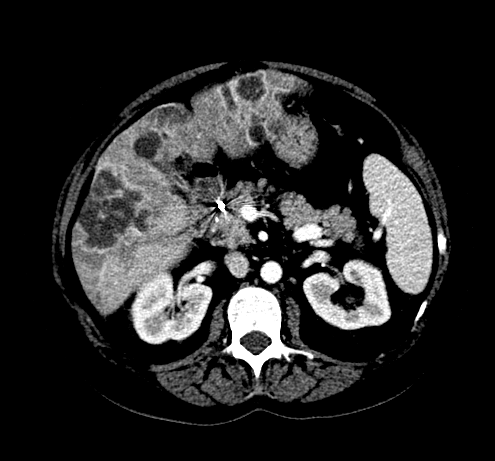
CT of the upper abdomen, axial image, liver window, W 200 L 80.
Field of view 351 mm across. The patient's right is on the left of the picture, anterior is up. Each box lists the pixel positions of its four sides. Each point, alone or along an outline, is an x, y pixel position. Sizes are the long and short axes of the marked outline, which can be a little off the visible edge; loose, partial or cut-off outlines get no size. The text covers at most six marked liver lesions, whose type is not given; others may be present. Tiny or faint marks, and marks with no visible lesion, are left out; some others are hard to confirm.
FINDINGS: There are at least eight marked areas on this slice; they are parts of at least three liver lesions. (1) Hypoattenuating mass, 6.6 x 5.3 cm, in the right lobe, subcapsular, outline (101, 170) (110, 171) (127, 189) (138, 192) (141, 195) (142, 202) (154, 211) (147, 229) (136, 232) (131, 238) (132, 250) (130, 257) (127, 259) (120, 256) (119, 244) (103, 248) (88, 247) (84, 242) (84, 234) (78, 223) (78, 216) (93, 180). (2a) Hypoattenuating part in the left liver lobe, abutting the liver capsule, at (252, 88). (2b) 2.7 x 1.8 cm ovoid hypoattenuating part in the liver, outline (173, 102) (181, 103) (190, 112) (191, 118) (183, 125) (168, 126) (159, 124) (154, 117) (154, 112) (159, 107). (2c) Round hypoattenuating part, 2.2 x 1.8 cm, in the liver, outline (148, 132) (155, 132) (161, 140) (160, 148) (155, 156) (150, 159) (136, 155) (133, 148) (136, 139). (3) Hypoattenuating lesion, in the right lobe, at (94, 259). (2d) Hypoattenuating part in the left lobe, at (278, 128). Lesion 1 is hypoattenuating to the liver parenchyma by about 60 HU (35 versus 95 HU). Its attenuation is heterogeneous, from about 15 to 95 HU. It is well circumscribed.
Summary: Multiple liver lesions in both lobes. All are hypoattenuating to the liver.